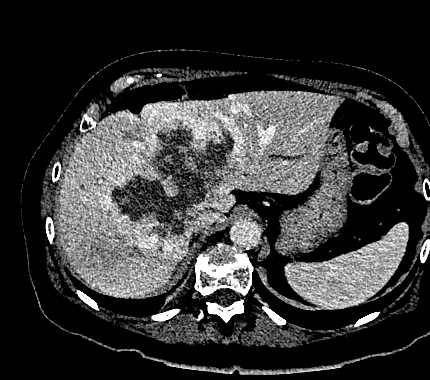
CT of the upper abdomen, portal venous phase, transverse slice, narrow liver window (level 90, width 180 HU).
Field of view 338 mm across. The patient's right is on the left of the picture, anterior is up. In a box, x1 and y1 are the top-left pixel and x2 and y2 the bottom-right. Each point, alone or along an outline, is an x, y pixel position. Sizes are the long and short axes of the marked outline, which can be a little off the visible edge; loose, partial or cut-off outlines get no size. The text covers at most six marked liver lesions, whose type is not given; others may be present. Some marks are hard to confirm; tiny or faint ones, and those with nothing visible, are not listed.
There is a large lobulated hypoattenuating lesion in the liver. Its attenuation is about 60 HU; the adjacent liver is about 110 HU. It enhances only in part, measuring from about 20 to 140 HU. It may consist of adjoining lesions. Location on the image: (156, 212).